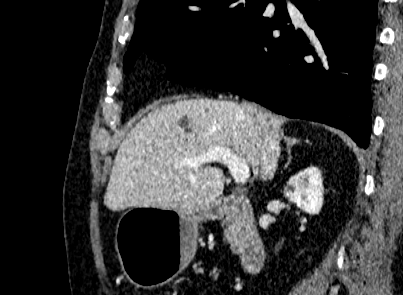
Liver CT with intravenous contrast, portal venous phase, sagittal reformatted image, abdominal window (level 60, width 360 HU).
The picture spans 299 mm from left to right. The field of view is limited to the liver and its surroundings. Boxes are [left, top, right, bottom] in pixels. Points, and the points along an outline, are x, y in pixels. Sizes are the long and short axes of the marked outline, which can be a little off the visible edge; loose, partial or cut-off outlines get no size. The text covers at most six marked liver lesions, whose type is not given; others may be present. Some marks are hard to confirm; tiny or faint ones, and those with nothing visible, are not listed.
- Findings: Ovoid hypoattenuating lesion in the liver, about 1.3 x 0.8 cm.
- Appearance: It measures about 20 HU against about 125 HU in the liver around it. Its margin is well defined.
- Position: 182,116 187,117 189,121 190,131 186,131 178,123 178,120.
- Impression: Ovoid hypoattenuating lesion, 1.3 cm, in the liver.